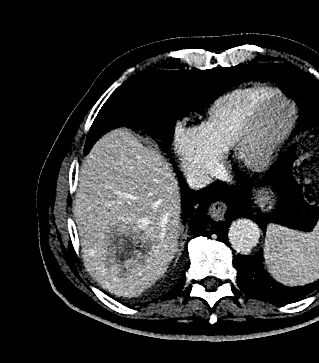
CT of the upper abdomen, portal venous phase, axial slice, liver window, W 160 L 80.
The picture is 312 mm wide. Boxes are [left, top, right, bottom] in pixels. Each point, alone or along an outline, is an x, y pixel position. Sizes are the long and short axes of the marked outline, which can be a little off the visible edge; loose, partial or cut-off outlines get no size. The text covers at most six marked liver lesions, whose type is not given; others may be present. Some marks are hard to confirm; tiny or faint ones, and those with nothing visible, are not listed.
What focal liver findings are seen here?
A round hypoattenuating mass lesion is seen in the right liver lobe, posteriorly; it measures about 51 by 47 mm on this slice.
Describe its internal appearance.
It is hypoattenuating to the liver parenchyma by about 30 HU (70 versus 100 HU).
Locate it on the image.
Its outline runs through 120,223 130,224 142,230 152,243 151,249 147,256 146,261 143,264 136,266 126,274 123,275 121,275 119,273 119,270 116,266 107,265 106,263 106,251 105,250 106,233 109,230 110,227.